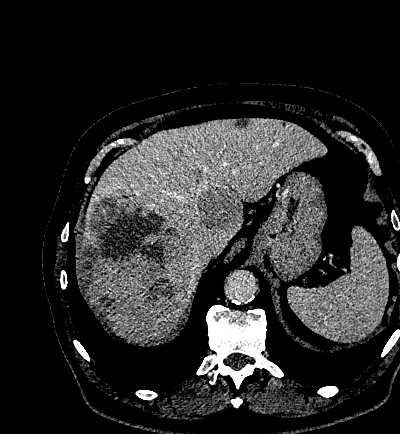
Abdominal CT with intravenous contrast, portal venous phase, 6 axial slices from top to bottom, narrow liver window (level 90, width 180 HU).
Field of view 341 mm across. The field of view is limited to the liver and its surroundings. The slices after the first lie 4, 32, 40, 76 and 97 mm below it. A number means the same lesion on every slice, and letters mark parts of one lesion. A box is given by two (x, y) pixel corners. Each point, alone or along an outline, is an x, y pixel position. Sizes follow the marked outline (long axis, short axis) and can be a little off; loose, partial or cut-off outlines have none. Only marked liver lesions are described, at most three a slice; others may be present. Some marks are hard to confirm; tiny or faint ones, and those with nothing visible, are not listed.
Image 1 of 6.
At least three marked liver lesions are seen on this slice. (1) Ovoid hypoattenuating lesion, 129 x 89 mm, mainly in the right lobe, within (84, 197)-(187, 342). (2) Rounded hypoattenuating lesion, 43 x 38 mm, mostly in the left hepatic lobe, within (198, 188)-(241, 230). (3) Rounded hypoattenuating focal lesion, 12 x 10 mm, in the left lobe, subcapsular, within (235, 118)-(247, 128). Lesion 1's attenuation is about 70 HU; the adjacent liver is about 95 HU. It enhances only in part, measuring from about 20 to 100 HU.
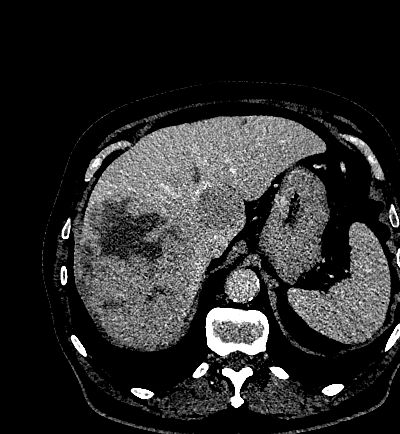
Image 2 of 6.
Four marked liver lesions are seen on this slice. (1) Large hypoattenuating lesion mostly in the right hepatic lobe, abutting the liver capsule, at (136, 269). (2) Round hypoattenuating lesion, 44 x 38 mm, mostly in the left hepatic lobe, within (198, 187)-(242, 229). (4) Oval hypoattenuating, poorly enhancing lesion, 12 x 8 mm, in the left hepatic lobe, within (192, 168)-(200, 182). Lesion 1's attenuation is about 70 HU; the adjacent liver is about 95 HU. It is partially enhancing, ranging from about 20 to 100 HU.
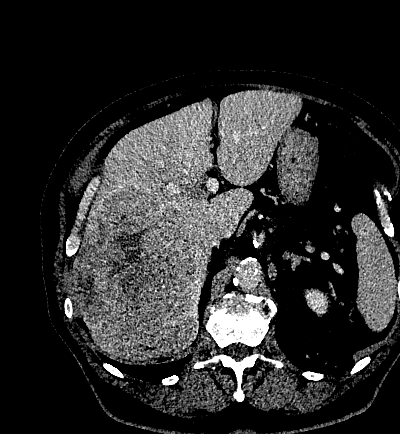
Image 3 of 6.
(1) This slice shows a hypoattenuating mass lesion mainly in the right lobe, subcapsular, about 152 x 102 mm. It measures about 75 HU against about 95 HU in the liver around it. Its bounding box is (73, 188)-(196, 364).
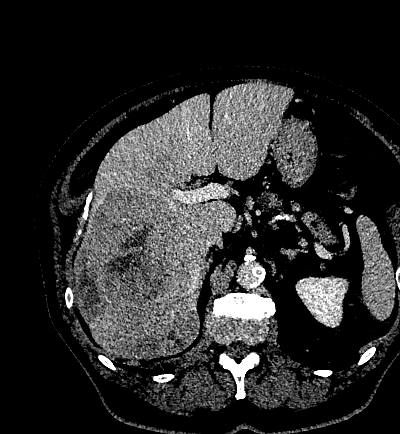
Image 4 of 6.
(1) There is a large mildly hypoattenuating mass mainly in the right lobe. It measures about 75 HU against about 90 HU in the liver around it. Location on the image: (134, 298).
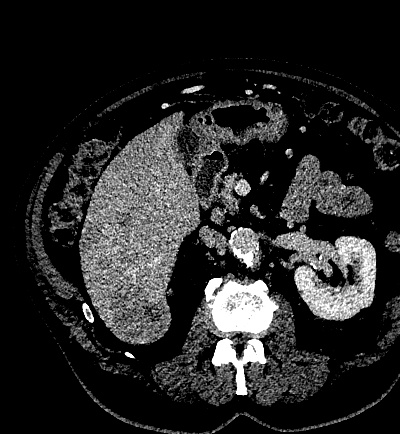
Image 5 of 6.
This slice shows at least three marked areas that join into one lesion outside it. (1a) Hypoattenuating part, in the right lobe, posteriorly, at (132, 311). This slice passes near its lower end. (1b) Hypoattenuating part, in the right liver lobe, at (92, 233). This slice passes near its lower end. (1c) Oval hypoattenuating part, in the right hepatic lobe, at (125, 220). It is larger on the slices above. Part 1a's attenuation is about 70 HU; the adjacent liver is about 90 HU.
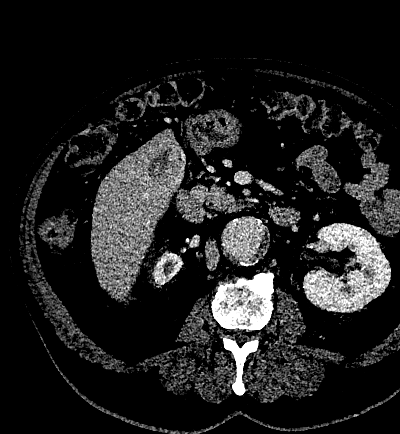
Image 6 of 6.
(5) Hypoattenuating lesion in the liver. It measures about 75 HU against about 95 HU in the liver around it. Location on the image: (167, 165).
Impression: Five marked liver lesions are seen on these slices in both lobes.